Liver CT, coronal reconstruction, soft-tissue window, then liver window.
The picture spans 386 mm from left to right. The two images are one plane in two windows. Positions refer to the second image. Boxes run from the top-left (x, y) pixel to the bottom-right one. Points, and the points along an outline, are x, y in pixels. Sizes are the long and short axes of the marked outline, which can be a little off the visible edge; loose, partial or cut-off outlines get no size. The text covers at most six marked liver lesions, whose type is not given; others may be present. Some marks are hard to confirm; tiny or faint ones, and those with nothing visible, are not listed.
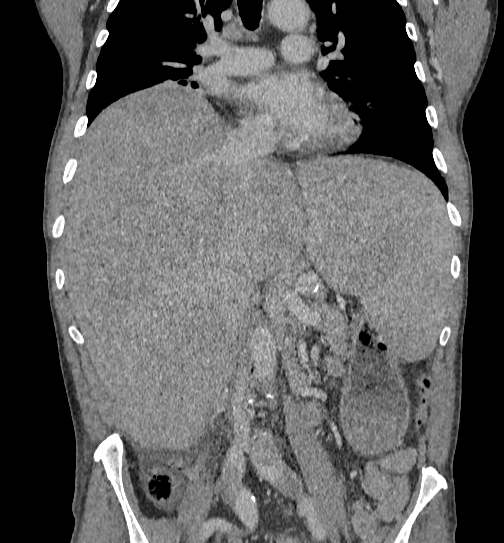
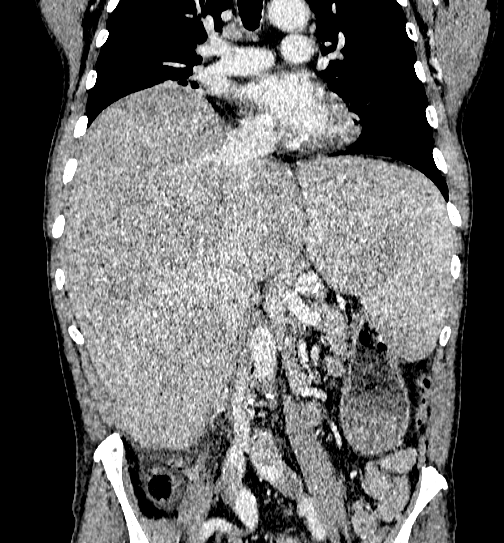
Description: This plane shows at least two marked liver lesions. (1) Heterogeneous lesion in the liver, at (279, 238). (2) Hypoattenuating lesion, in the liver, at (219, 201). This plane passes near its edge.
Conclusion: Multiple liver lesions.